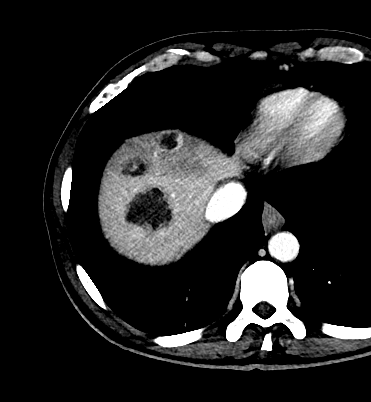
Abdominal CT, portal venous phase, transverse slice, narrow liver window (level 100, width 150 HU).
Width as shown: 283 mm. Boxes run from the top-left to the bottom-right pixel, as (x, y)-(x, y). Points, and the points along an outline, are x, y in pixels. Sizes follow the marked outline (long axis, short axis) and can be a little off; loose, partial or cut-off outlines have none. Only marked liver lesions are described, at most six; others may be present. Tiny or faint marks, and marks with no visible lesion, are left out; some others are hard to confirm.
On this image: This slice shows two marked liver lesions. (1) Round hypoattenuating lesion, 35 x 32 mm, in the right liver lobe, within (126, 188)-(171, 229). (2) Hypoattenuating lesion, mainly in the right lobe, at (134, 163). It is larger on the slices below. Lesion 1 is hypoattenuating to the liver parenchyma by about 80 HU (40 versus 120 HU). It is well circumscribed.
Summary: Two liver lesions in the right lobe on this slice.